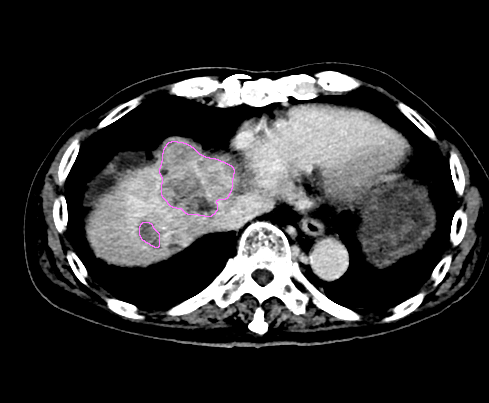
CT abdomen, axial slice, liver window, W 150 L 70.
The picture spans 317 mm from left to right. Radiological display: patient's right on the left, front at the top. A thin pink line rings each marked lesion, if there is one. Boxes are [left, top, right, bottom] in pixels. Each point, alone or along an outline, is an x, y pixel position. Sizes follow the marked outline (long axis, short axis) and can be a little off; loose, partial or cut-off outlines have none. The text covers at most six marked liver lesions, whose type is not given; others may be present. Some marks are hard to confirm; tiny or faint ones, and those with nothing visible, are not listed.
On this image: This slice shows two marked areas that join into one lesion outside it. (1a) Heterogeneous part, 54 by 47 mm, mostly in the right hepatic lobe, at (192, 182). (1b) Ovoid hypoattenuating part, 18 by 10 mm, in the right lobe, at (147, 232). Part 1a is heterogeneous, ranging from about 50 to 105 HU.